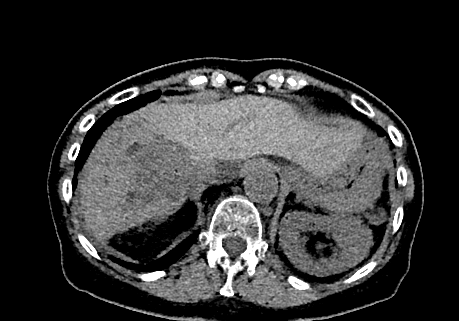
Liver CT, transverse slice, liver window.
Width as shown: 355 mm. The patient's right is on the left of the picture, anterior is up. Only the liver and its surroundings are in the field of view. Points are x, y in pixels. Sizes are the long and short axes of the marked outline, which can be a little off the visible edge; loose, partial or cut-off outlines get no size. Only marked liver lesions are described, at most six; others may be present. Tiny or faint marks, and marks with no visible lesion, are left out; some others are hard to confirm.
FINDINGS: This slice shows a lesion mostly in the right hepatic lobe. It lies at (155, 168).
IMPRESSION: Lesion mostly in the right hepatic lobe on this slice.